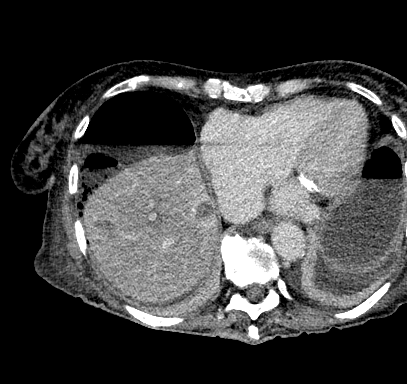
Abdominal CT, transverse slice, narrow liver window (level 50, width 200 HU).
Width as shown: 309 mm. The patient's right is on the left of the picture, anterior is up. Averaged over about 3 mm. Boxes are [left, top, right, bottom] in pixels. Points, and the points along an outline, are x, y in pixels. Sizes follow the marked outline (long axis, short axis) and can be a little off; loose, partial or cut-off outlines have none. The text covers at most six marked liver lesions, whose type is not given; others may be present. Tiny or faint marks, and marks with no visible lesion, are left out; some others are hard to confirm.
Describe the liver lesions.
This slice shows two marked liver lesions. (1) Rounded hypoattenuating focal lesion, 15 x 13 mm, in the liver, within [196, 202, 214, 218]. (2) 14 x 11 mm hypoattenuating lesion in the right lobe, within [96, 221, 113, 234].
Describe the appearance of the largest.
Lesion 1 measures about 40 HU against about 75 HU in the liver around it.